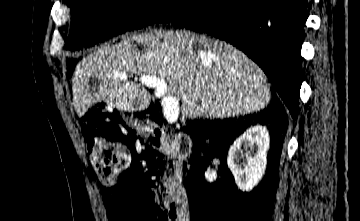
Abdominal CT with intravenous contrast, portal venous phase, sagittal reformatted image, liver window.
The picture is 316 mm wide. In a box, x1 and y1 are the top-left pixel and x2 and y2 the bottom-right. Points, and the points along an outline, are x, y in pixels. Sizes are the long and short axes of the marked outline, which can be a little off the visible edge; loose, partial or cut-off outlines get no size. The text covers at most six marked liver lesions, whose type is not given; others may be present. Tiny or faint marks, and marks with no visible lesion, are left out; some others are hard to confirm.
Findings: This plane shows at least three marked liver lesions. (1) Hypoattenuating, poorly enhancing lesion, 1.5 x 1.1 cm, in the left liver lobe, outline 90,77 97,77 99,81 99,86 95,92 91,92 88,88 88,81. (2) Hypoattenuating, poorly enhancing lesion, 1.5 x 1.0 cm, in the liver, outline 133,41 135,43 146,44 147,46 146,51 144,53 139,53 135,49 132,43. (3) Hypoattenuating focal lesion, 0.8 cm, in the liver, outline 133,99 137,99 139,103 137,107 133,107 131,105 131,101. Lesion 3 is too small to characterize. Lesion 1 is hypoattenuating to the liver parenchyma by about 45 HU (45 versus 90 HU).
Summary: Multiple liver lesions, up to 1.5 cm here. All are hypoattenuating to the liver.